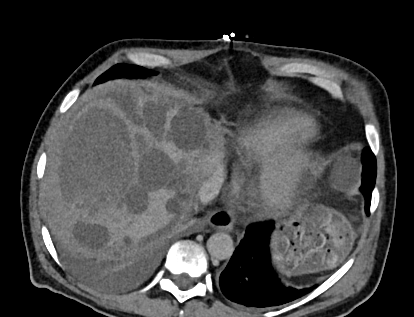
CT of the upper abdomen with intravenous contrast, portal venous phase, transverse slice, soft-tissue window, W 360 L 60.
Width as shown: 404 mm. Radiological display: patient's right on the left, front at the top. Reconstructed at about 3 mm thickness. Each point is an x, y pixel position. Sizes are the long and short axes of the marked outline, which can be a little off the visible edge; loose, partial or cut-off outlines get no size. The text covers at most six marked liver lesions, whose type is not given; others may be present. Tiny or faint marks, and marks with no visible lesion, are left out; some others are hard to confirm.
One marked liver lesion appears as four separate parts on this slice. (1a) Hypoattenuating part, 142 by 95 mm overall, in the liver, at (98, 170). (1b) Hypoattenuating part, 113 by 39 mm overall, mainly in the left lobe, at (188, 130). (1c) 38 by 27 mm hypoattenuating part in the right lobe, toward the back, at (94, 237). (1d) Hypoattenuating part in the right hepatic lobe, toward the back, at (127, 241). Part 1a measures about 25 HU against about 60 HU in the liver around it. It may consist of adjoining lesions.